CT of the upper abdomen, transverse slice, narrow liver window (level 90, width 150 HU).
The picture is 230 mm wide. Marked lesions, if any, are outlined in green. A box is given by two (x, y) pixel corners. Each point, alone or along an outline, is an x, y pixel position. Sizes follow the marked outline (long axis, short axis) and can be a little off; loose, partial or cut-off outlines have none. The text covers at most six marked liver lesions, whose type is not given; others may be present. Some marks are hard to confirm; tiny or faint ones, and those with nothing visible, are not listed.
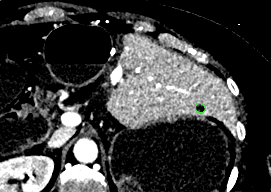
On this image: Hypoattenuating lesion in the liver, about 8 mm.
Conclusion: Hypoattenuating lesion in the liver, 8 mm on this slice.